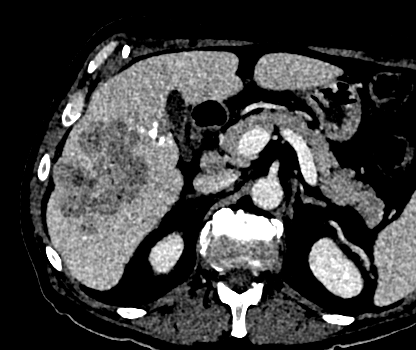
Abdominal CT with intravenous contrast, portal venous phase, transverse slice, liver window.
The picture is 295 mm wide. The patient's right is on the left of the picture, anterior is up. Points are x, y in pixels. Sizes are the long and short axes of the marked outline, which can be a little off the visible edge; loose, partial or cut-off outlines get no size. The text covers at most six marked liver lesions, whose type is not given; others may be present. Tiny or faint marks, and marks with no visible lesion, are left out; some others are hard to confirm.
Description: This slice shows a hypoattenuating lesion in the right lobe, about 9.4 x 5.8 cm. It measures about 80 HU against about 110 HU in the liver around it.
IMPRESSION: Hypoattenuating lesion in the right lobe, 9.4 cm on this slice.